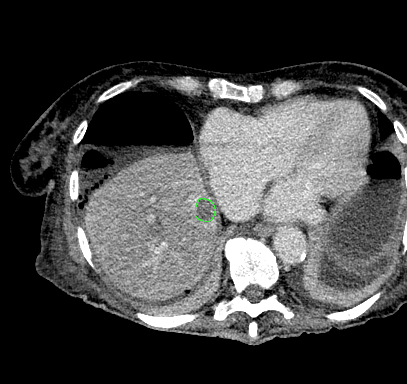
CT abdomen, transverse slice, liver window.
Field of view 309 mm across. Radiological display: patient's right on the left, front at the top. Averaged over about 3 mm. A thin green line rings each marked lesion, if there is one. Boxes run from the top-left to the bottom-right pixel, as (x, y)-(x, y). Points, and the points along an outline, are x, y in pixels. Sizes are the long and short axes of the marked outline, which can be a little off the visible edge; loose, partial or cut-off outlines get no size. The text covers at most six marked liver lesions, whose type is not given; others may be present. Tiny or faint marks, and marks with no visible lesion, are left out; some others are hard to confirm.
On this image: Round hypoattenuating focal lesion in the liver, about 1.7 x 1.5 cm. It is hypoattenuating to the liver parenchyma by about 25 HU (45 versus 70 HU).
Impression: Round hypoattenuating focal lesion in the liver, up to 1.7 cm here.